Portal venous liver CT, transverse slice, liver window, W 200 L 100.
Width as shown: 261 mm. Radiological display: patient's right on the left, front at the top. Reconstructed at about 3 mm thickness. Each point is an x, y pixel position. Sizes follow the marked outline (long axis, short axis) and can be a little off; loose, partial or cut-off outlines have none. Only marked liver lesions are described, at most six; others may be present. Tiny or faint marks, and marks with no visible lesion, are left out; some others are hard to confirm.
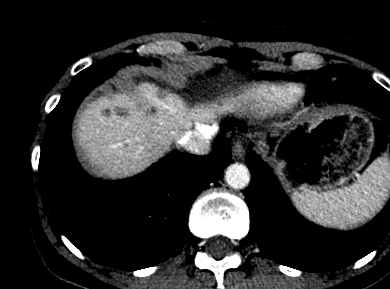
On this image: Three marked liver lesions are seen on this slice. (1) Hypoattenuating focal lesion, 8 x 6 mm, in the right hepatic lobe, at (120, 111). (2) Hypoattenuating focal lesion, 6 mm, in the right hepatic lobe, at (106, 112). (3) 6 mm hypoattenuating lesion in the liver, at (152, 110). Lesions 2 and 3 are too small to characterize.
IMPRESSION: Three liver lesions, the largest 8 mm on this slice. All are hypoattenuating to the liver.